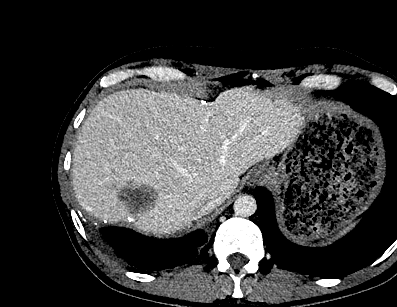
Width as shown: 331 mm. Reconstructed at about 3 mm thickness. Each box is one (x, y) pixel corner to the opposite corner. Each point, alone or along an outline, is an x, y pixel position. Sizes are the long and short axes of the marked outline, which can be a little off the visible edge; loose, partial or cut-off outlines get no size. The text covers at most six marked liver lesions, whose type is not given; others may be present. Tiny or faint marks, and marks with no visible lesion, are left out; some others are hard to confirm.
Abdominal CT, axial image, liver window.
On this image: There is a hypoattenuating mass in the right hepatic lobe, posteriorly, measuring about 3.4 x 2.7 cm. Its attenuation is about 50 HU; the adjacent liver is about 95 HU. Its edge follows 128,181 148,185 156,191 157,193 156,200 151,208 146,211 135,214 132,214 128,211 119,200 117,190 121,185.
Impression: Hypoattenuating mass, 3.4 cm, in the right hepatic lobe.